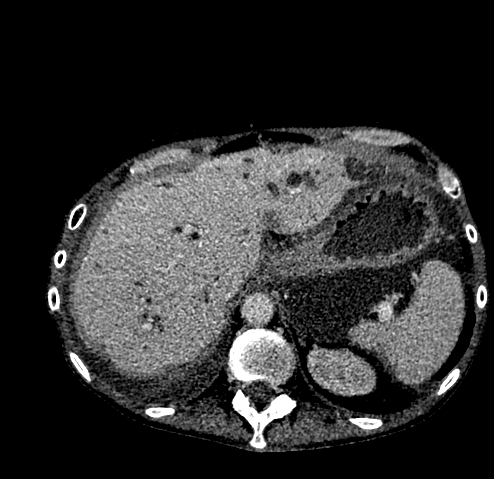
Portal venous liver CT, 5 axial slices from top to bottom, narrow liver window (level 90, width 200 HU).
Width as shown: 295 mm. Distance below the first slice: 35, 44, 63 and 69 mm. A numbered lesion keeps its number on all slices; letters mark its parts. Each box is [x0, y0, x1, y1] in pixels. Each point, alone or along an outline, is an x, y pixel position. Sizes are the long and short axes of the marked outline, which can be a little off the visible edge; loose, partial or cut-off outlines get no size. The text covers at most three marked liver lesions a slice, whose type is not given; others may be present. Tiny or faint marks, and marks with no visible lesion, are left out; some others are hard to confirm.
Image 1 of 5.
Three focal liver lesions are marked on this slice. (1) Poorly enhancing, hypoattenuating lesion, in the left lobe, at (359, 169). (2) Hypoattenuating focal lesion, in the left hepatic lobe, at (271, 222). (3) Hypoattenuating lesion, in the left liver lobe, at (281, 149). It is larger on the slices below. Lesion 1 measures about 35 HU against about 80 HU in the liver around it.
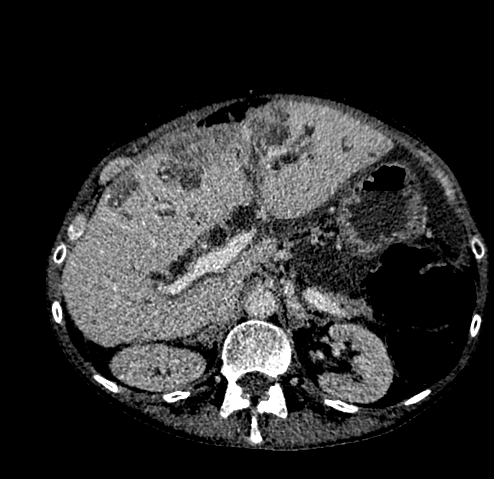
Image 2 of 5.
This slice shows two marked liver lesions. (4) Large hypoattenuating mass, mainly in the left lobe, subcapsular, at (186, 151). (5) Hypoattenuating focal lesion, 22 by 13 mm, mostly in the right hepatic lobe, within [108, 176, 139, 206]. Lesion 4's attenuation is about 75 HU; the adjacent liver is about 100 HU. Its outline is notched, as when neighboring lesions touch.
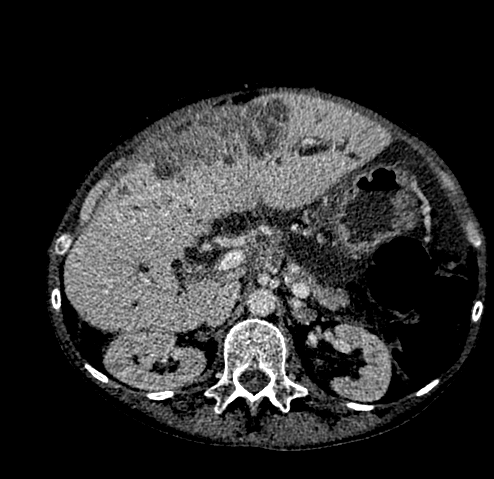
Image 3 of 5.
Two marked liver lesions are seen on this slice. (4) Hypoattenuating lesion, 89 by 34 mm, mostly in the left hepatic lobe, within [153, 99, 289, 179]. (5) Hypoattenuating lesion, in the right lobe, at (123, 190). This slice passes near its lower end. Lesion 4 measures about 70 HU against about 100 HU in the liver around it.
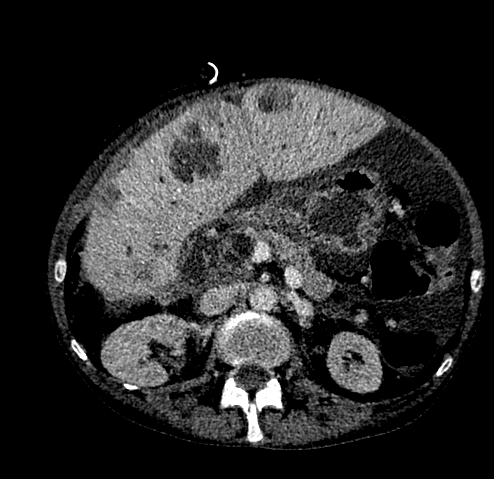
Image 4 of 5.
This slice shows four marked liver lesions. (4) Hypoattenuating mass lesion mostly in the left hepatic lobe, at (196, 153). (6) Hypoattenuating, poorly enhancing focal lesion, in the left liver lobe, at (276, 102). (7) 17 by 12 mm hypoattenuating lesion in the right hepatic lobe, within [99, 187, 120, 213]. Lesion 4's attenuation is about 55 HU; the adjacent liver is about 100 HU. It enhances only in part, measuring from about 25 to 105 HU.
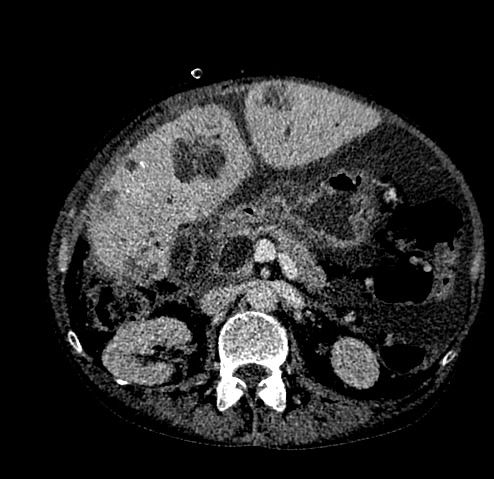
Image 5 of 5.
Five focal liver lesions are marked on this slice. (4) Hypoattenuating lesion, mostly in the left hepatic lobe, at (200, 155). (8) Hypoattenuating focal lesion, in the right liver lobe, at (140, 267). (6) Hypoattenuating lesion, in the left liver lobe, at (283, 102). Lesion 4 measures about 45 HU against about 105 HU in the liver around it. It is partially enhancing, ranging from about 20 to 90 HU.
Summary: Nine marked liver lesions are seen on these slices in both lobes.